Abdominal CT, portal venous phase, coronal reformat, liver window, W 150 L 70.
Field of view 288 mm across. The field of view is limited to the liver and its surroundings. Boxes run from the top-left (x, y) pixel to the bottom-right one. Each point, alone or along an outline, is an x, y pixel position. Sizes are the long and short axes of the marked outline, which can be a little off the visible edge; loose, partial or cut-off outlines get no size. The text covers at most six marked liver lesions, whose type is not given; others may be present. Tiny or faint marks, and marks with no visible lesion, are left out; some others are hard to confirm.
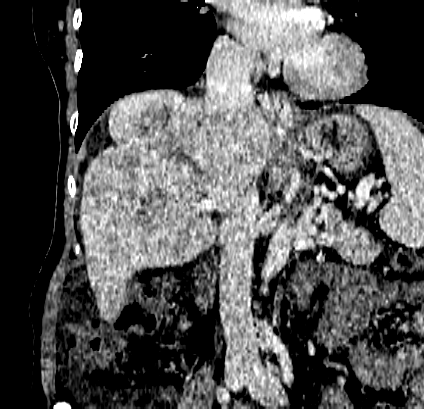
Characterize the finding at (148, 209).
Hypoattenuating lesion in the right liver lobe. It is hypoattenuating to the liver parenchyma by about 20 HU (75 versus 95 HU). It enhances unevenly, from about 45 to 105 HU.
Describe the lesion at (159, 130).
Large hypoattenuating lesion in the right lobe. Its attenuation is about 80 HU; the adjacent liver is about 100 HU. It shows heterogeneous contrast enhancement, from about 45 to 105 HU. It could be a cluster of lesions or two adjacent lesions that have merged.